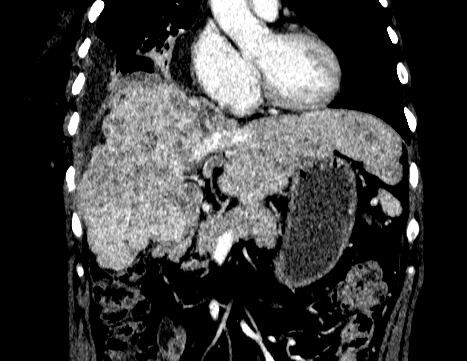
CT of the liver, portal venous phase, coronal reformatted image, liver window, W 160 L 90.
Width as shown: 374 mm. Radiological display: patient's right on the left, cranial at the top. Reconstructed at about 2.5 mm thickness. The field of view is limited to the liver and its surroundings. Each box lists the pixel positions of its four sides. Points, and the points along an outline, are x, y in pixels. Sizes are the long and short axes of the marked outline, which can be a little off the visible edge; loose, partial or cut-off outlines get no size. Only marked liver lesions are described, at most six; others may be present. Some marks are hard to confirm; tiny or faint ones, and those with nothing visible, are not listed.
This plane shows at least seven marked areas, which belong to at least five liver lesions. (1a) Lobulated hypoattenuating part, in the liver, at (198, 119). (1b) Faintly hypoattenuating part mostly in the right hepatic lobe, at (115, 184). (2) Hypoattenuating lesion, in the liver, at (151, 139). (3) Hypoattenuating lesion, in the liver, at (189, 191). (1c) Hypoattenuating part, in the right liver lobe, at (122, 121). (4) 6 mm hypoattenuating lesion in the left liver lobe, within left=366, top=134, right=372, bottom=139. Lesion 4 is too small to characterize. Part 1a's attenuation is about 95 HU; the adjacent liver is about 115 HU. It shows heterogeneous contrast enhancement, from about 65 to 130 HU. Its outline is notched, as when neighboring lesions touch.